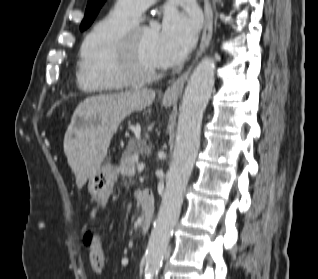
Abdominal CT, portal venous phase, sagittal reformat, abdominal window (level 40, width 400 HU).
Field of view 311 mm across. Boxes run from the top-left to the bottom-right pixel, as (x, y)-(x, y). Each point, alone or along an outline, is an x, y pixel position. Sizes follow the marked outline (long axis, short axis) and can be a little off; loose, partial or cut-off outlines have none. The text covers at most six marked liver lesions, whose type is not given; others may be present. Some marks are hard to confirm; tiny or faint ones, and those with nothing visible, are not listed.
- Findings: A hypoattenuating, poorly enhancing focal lesion is seen in the left lobe; it measures about 29 by 14 mm on this plane.
- Appearance: It is hypoattenuating to the liver parenchyma by about 40 HU (45 versus 85 HU).
- Position: It lies within (73, 115)-(101, 128).
- Impression: Hypoattenuating, poorly enhancing focal lesion, 2.9 cm, in the left lobe.